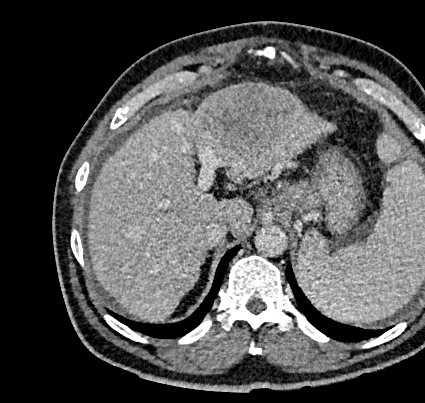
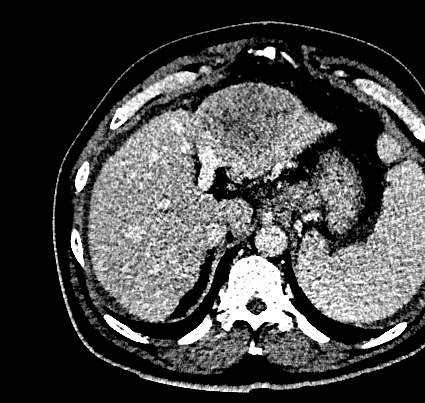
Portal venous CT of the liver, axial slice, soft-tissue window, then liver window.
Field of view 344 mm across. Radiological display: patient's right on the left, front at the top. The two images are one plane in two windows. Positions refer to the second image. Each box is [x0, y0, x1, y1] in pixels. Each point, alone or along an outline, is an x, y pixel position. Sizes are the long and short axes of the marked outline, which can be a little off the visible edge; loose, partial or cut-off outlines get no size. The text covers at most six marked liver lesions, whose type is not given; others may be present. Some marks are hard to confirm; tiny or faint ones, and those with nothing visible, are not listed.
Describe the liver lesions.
This slice shows a hypoattenuating mass lesion in the left liver lobe, abutting the liver capsule, about 77 by 58 mm.
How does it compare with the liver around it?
It measures about 75 HU against about 100 HU in the liver around it.
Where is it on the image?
It lies within [202, 82, 295, 154].